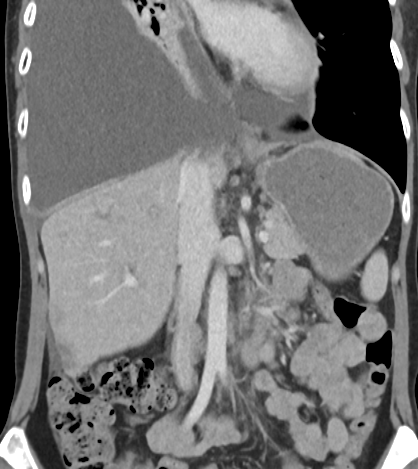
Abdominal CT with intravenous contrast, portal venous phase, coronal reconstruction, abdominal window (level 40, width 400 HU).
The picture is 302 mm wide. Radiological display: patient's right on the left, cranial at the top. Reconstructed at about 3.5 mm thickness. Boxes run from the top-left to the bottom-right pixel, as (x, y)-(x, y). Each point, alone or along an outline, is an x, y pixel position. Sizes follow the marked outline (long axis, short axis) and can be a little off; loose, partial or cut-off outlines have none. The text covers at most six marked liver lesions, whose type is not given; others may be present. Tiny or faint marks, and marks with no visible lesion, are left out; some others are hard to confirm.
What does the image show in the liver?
Two focal liver lesions are marked on this plane. (1) 2.0 x 0.8 cm poorly enhancing, hypoattenuating focal lesion in the right lobe, outline (62, 343) (70, 347) (71, 359) (76, 364) (75, 367) (68, 368) (66, 366) (65, 358) (59, 350) (59, 345) (61, 345). (2) Hypoattenuating lesion, 1.0 x 0.8 cm, in the right hepatic lobe, outline (55, 310) (60, 310) (63, 313) (63, 319) (60, 323) (56, 323) (54, 320) (53, 313).
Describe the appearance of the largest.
Lesion 1 measures about 55 HU against about 95 HU in the liver around it.